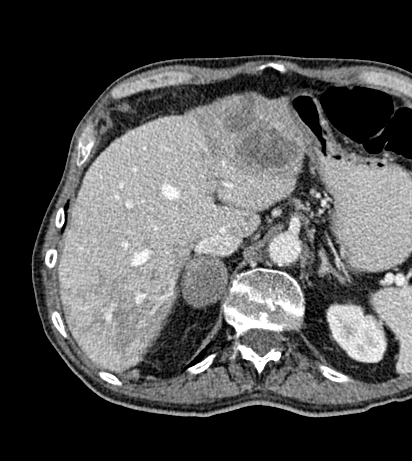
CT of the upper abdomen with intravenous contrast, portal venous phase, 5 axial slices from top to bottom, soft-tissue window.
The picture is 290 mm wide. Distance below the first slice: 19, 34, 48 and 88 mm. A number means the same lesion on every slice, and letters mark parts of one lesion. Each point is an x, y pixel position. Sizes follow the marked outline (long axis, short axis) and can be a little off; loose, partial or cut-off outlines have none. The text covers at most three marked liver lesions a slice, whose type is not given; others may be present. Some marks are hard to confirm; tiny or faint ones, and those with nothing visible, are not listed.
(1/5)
(1) This slice shows a lobulated poorly enhancing, hypoattenuating mass in the left hepatic lobe, about 6.3 x 3.8 cm overall. Its attenuation is about 55 HU; the adjacent liver is about 105 HU. It may consist of adjoining lesions.
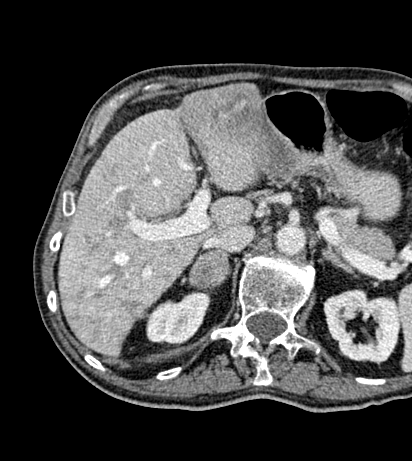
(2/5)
There are five marked areas on this slice; they are parts of four liver lesions. (1) Hypoattenuating lesion, in the left lobe, at (237, 115). (2) Round hypoattenuating focal lesion, 1.4 x 1.2 cm, in the right lobe, at (125, 199). (3) Hypoattenuating focal lesion in the right lobe, at (115, 224). Lesion 1's attenuation is about 70 HU; the adjacent liver is about 100 HU. It shows heterogeneous contrast enhancement, from about 40 to 110 HU.
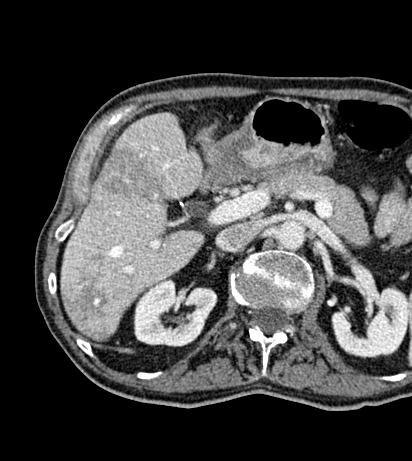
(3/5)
This slice shows two marked liver lesions. (4) 4.3 x 3.3 cm oval hypoattenuating lesion in the right hepatic lobe, subcapsular, at (125, 173). (5) Hypoattenuating lesion in the right lobe, posteriorly, subcapsular, at (85, 301). Lesion 4's attenuation is about 90 HU; the adjacent liver is about 120 HU.
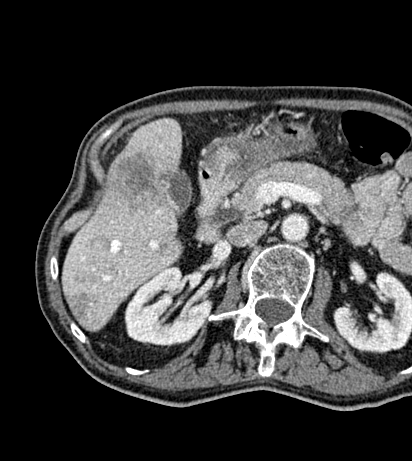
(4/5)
Two focal liver lesions are marked on this slice. (4) 4.4 x 3.3 cm ovoid hypoattenuating lesion in the right hepatic lobe, at (134, 177). (5) Hypoattenuating mass lesion, in the right lobe, posteriorly, abutting the liver capsule, at (83, 302). Lesion 4 measures about 70 HU against about 120 HU in the liver around it. It is partially enhancing, ranging from about 35 to 105 HU.
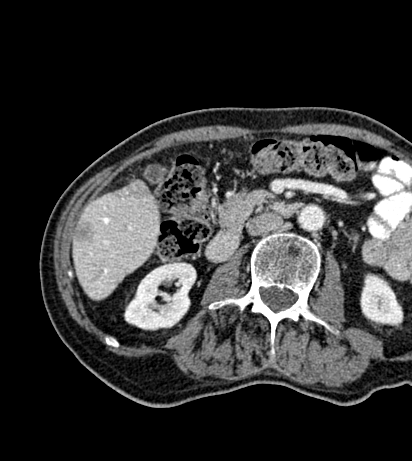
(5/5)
(6) A hypoattenuating lesion is seen in the right hepatic lobe; it measures about 1.4 x 1.2 cm on this slice. It is hypoattenuating to the liver parenchyma by about 50 HU (80 versus 130 HU). Location on the image: (84, 232).
IMPRESSION: Six marked liver lesions are seen on these slices in both lobes.